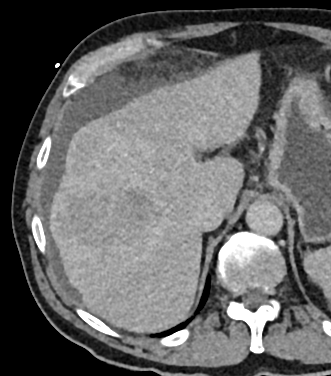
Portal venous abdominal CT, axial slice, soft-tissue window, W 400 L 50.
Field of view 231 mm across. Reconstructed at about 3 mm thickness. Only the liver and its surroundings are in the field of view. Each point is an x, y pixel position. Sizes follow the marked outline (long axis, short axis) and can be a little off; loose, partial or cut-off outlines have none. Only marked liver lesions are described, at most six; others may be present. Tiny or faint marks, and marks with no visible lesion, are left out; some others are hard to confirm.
FINDINGS: Oval hypoattenuating mass lesion in the right hepatic lobe, about 7.0 x 4.3 cm. Its attenuation is about 85 HU; the adjacent liver is about 110 HU.
IMPRESSION: Oval hypoattenuating mass lesion in the right hepatic lobe, 7.0 cm on this slice.